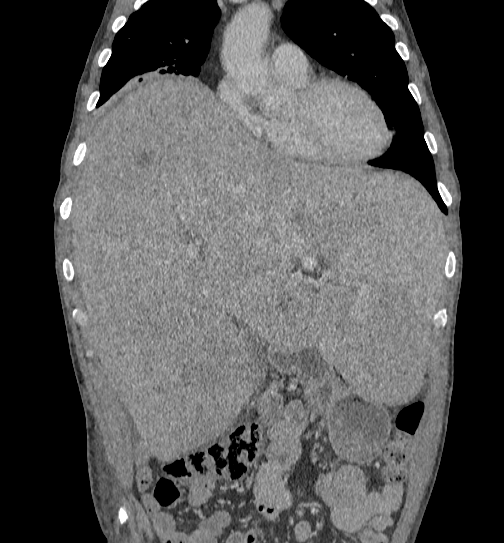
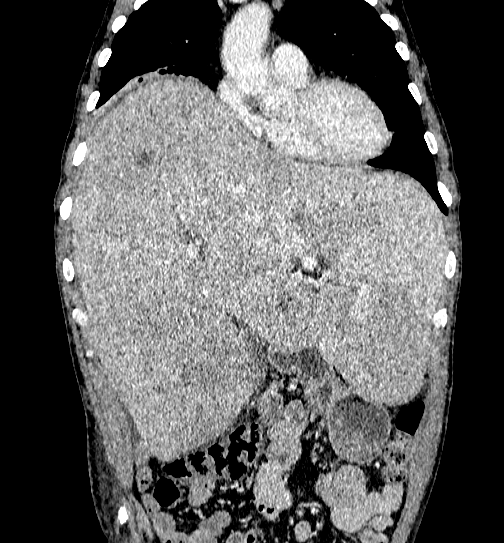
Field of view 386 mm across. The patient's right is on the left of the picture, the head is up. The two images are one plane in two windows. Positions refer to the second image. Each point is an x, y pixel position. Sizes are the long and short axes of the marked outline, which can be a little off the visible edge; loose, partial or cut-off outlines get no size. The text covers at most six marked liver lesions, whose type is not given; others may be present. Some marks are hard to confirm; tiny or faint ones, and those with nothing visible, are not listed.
CT of the upper abdomen, coronal reformatted image, soft-tissue window, then liver window.
On this image: This plane shows at least three marked liver lesions. (1) Large lobulated mildly hypoattenuating mass in the left lobe, at (328, 231). (2) Hypoattenuating lesion, 18 x 18 mm, in the right liver lobe, at (142, 156). (3) Slightly hypoattenuating focal lesion, in the left hepatic lobe, at (261, 268). Lesion 1's attenuation is about 65 HU; the adjacent liver is about 80 HU. Its outline is notched, as when neighboring lesions touch.
IMPRESSION: Multiple liver lesions in both lobes. All are hypoattenuating to the liver.